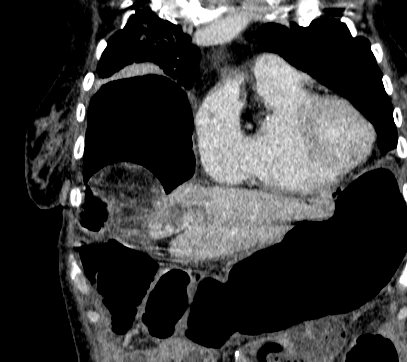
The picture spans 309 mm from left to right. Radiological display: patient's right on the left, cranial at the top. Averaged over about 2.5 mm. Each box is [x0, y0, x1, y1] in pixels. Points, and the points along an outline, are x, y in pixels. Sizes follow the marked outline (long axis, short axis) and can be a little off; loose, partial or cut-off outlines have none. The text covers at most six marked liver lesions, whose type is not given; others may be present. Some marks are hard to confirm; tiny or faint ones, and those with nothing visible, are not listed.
CT of the liver, coronal reformat, liver window.
- Findings: Hypoattenuating mass in the liver.
- Appearance: Its attenuation is about 50 HU; the adjacent liver is about 70 HU. It may consist of adjoining lesions.
- Position: (170, 215).
- Impression: Hypoattenuating mass in the liver on this plane.